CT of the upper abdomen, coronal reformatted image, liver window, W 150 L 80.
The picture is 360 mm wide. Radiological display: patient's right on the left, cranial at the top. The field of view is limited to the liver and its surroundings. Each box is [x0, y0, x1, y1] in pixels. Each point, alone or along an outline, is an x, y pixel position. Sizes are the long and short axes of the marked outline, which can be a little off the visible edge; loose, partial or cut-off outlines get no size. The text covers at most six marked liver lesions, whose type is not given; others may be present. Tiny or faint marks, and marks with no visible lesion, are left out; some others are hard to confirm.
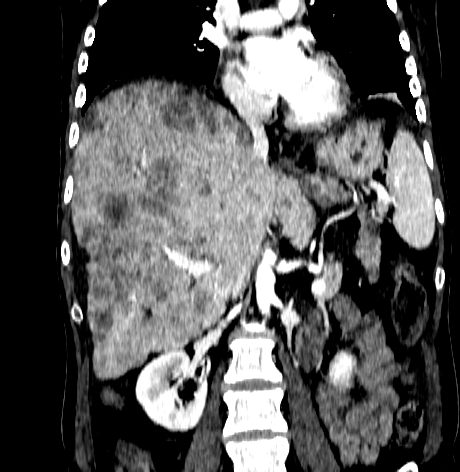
Findings: There are at least six marked areas on this plane; they are parts of at least three liver lesions. (1a) Large hypoattenuating part, in the right liver lobe, at (122, 266). (1b) Large hypoattenuating part, mainly in the right lobe, at (183, 111). (1c) Hypoattenuating part, in the right hepatic lobe, at (189, 247). (2) Hypoattenuating lesion, mostly in the right hepatic lobe, at (199, 177). (1d) 19 by 16 mm hypoattenuating part in the right hepatic lobe, within [191, 291, 212, 313]. (3) Hypoattenuating lesion, 15 by 13 mm, in the right liver lobe, within [85, 115, 102, 132]. Part 1a's attenuation is about 80 HU; the adjacent liver is about 100 HU. It could be a cluster of lesions or two adjacent lesions that have merged.
Impression: Multiple liver lesions in the right lobe. All are hypoattenuating to the liver.